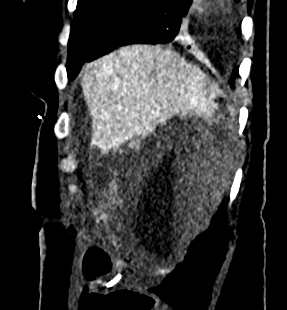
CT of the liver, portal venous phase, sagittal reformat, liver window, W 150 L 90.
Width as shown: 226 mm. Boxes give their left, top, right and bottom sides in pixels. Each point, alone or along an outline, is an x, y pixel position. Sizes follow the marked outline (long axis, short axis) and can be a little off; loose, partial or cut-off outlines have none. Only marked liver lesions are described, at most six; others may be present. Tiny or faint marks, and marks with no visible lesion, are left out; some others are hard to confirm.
Findings: Large hypoattenuating lesion in the right lobe, abutting the liver capsule. It is hypoattenuating to the liver parenchyma by about 70 HU (50 versus 120 HU). It is partially enhancing, ranging from about 20 to 75 HU. Position: (170, 182).
Impression: Large hypoattenuating lesion in the right lobe on this plane.